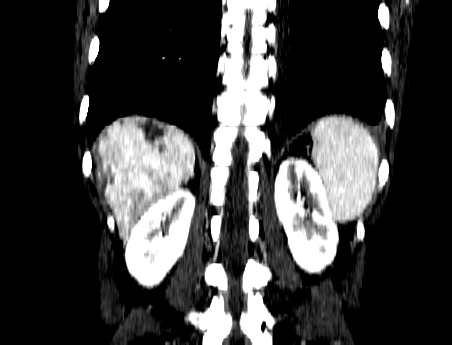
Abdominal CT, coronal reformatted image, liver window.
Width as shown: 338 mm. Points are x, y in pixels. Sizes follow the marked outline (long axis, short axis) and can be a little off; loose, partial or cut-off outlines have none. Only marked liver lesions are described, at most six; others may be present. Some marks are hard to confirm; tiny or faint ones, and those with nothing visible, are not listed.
- Findings: This plane shows two marked liver lesions. (1) Lesion in the right liver lobe, at (157, 181). (2) Hypoattenuating lesion in the right lobe, at (153, 132).
- Impression: Multiple liver lesions in the right lobe.